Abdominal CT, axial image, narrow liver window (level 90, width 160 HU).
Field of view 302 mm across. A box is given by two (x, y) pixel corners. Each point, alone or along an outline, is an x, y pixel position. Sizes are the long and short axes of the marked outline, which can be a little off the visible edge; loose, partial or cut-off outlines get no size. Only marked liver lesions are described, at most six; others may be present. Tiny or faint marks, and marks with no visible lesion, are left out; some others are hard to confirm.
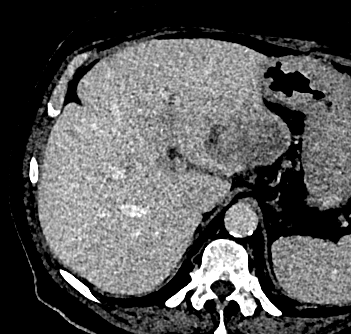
Findings: A hypoattenuating mass lesion is seen in the left lobe, subcapsular; it measures about 74 by 46 mm on this slice. Its attenuation is about 75 HU; the adjacent liver is about 100 HU. Location on the image: (204, 115)-(289, 168).
Summary: Hypoattenuating mass lesion, 7.4 cm, in the left lobe.